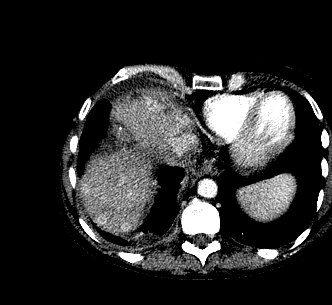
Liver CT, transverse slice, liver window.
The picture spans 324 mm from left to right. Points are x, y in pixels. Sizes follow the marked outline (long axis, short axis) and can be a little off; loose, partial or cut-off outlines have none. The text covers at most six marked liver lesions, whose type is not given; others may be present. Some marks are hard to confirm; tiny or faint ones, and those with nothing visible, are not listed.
- Findings: This slice shows a hyperattenuating lesion in the right liver lobe, posteriorly. It is larger on the slices above.
- Position: (124, 226).
- Impression: Hyperattenuating lesion in the right liver lobe.